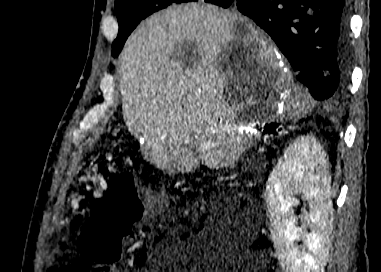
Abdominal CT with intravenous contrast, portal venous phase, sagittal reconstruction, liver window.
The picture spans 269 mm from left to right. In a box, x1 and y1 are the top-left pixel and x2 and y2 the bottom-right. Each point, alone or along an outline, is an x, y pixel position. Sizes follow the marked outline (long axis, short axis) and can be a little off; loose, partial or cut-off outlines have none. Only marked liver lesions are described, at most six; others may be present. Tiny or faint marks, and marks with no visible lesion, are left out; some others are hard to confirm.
Description: One marked liver lesion appears as two separate parts on this plane. (1a) Hypoattenuating part, 7.7 x 4.5 cm, in the right lobe, outline 237,18 243,18 247,21 251,27 254,39 259,44 261,56 281,69 286,82 286,92 281,105 280,115 271,121 251,123 238,121 236,110 228,104 223,95 224,79 217,68 216,59 222,45 231,39 231,25. (1b) 2.2 x 2.1 cm hypoattenuating, poorly enhancing part in the right hepatic lobe, outline 182,40 192,40 196,44 199,52 199,61 194,68 184,68 181,65 175,63 171,58 171,54 175,45. Part 1a's attenuation is about 35 HU; the adjacent liver is about 80 HU. It contains markedly hyperattenuating material (over 300 HU) at (280, 109).